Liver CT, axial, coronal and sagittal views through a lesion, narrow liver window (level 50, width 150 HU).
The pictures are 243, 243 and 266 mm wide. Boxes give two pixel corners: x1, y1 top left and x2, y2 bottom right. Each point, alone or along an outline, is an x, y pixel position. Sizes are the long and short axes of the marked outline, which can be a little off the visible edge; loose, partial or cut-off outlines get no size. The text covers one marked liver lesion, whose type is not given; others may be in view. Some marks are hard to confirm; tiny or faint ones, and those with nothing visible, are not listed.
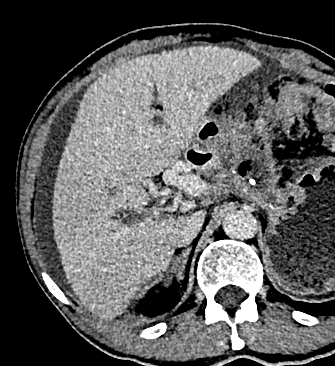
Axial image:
A hypoattenuating focal lesion is seen in the right hepatic lobe. It is hypoattenuating to the liver parenchyma by about 40 HU (30 versus 70 HU). It lies at (128, 216).
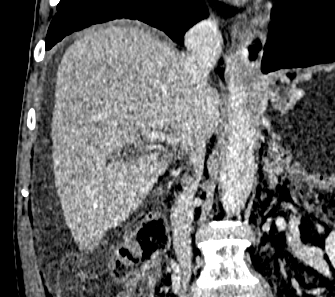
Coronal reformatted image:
Location on the image: (128, 154).
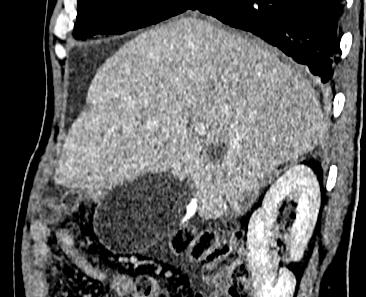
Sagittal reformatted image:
18 x 14 mm. Outline: 215,143 224,143 226,150 222,161 220,163 213,164 208,157 207,151 208,147 210,145 214,145.
Summary: Hypoattenuating focal lesion in the right hepatic lobe.